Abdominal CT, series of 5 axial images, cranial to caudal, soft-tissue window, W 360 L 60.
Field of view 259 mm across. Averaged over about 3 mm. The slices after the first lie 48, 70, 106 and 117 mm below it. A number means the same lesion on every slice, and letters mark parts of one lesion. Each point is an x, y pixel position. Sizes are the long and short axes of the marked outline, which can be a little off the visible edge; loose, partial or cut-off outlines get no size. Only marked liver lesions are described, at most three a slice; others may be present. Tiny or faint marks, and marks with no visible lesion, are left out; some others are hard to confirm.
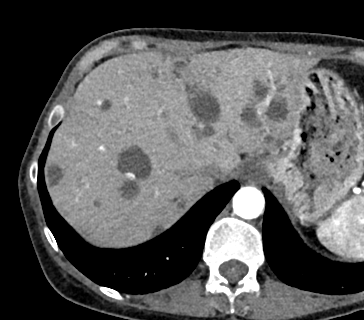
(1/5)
This slice shows at least nine marked liver lesions. (1) Heterogeneous lesion, in the left liver lobe, at (265, 110). (2) Lobulated hypoattenuating lesion, in the right liver lobe, at (133, 161). This slice passes near its upper end. (3) Lobulated hypoattenuating lesion, mainly in the left lobe, at (204, 105). This slice passes near its upper end. Lesion 1's attenuation is heterogeneous, from about 5 to 135 HU. It may consist of adjoining lesions.
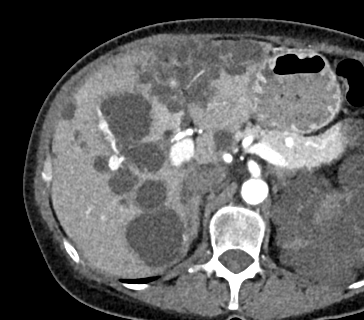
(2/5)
This slice shows nine marked areas, which belong to six liver lesions. (3) Lobulated hypoattenuating mass lesion mainly in the left lobe, 90 x 45 mm overall, at (182, 89). (2a) Lobulated hypoattenuating part, 76 x 42 mm overall, in the right hepatic lobe, at (156, 236). (2b) Round hypoattenuating part, 41 x 37 mm, mainly in the right lobe, at (128, 115). Lesion 3 is hypoattenuating to the liver parenchyma by about 70 HU (30 versus 100 HU). Its attenuation is heterogeneous, from about 5 to 70 HU.
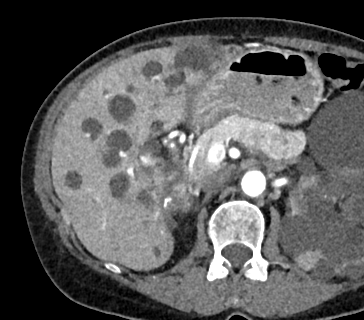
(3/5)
This slice shows nine marked areas, which belong to five liver lesions. (3) Large hypoattenuating lesion in the liver, at (197, 59). (2a) Ovoid hypoattenuating part, in the right lobe, at (117, 142). This slice passes near its lower end. (2b) Hypoattenuating part, in the right liver lobe, toward the front, at (121, 108). It is larger on the slices above. Lesion 3's attenuation is about 20 HU; the adjacent liver is about 100 HU. It is heterogeneous, ranging from about 0 to 85 HU.
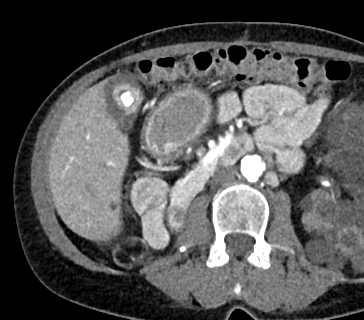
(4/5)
(4) A hypoattenuating lesion is seen in the right liver lobe; it measures about 6 mm on this slice. It is too small to characterize. It lies at (113, 206).
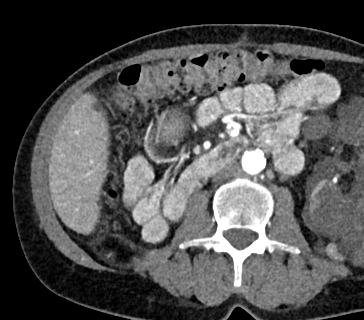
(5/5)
(5) Hypoattenuating lesion in the right hepatic lobe, toward the front, subcapsular, about 8 x 6 mm. It is too small to characterize. Location on the image: (97, 105).
IMPRESSION: The scan holds more than 15 marked liver lesions in both lobes. The largest by volume has a longest axial diameter of 76 mm over all slices, spans 100 mm from top to bottom and holds about 160 mL.